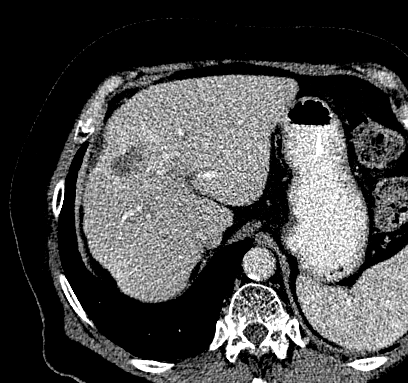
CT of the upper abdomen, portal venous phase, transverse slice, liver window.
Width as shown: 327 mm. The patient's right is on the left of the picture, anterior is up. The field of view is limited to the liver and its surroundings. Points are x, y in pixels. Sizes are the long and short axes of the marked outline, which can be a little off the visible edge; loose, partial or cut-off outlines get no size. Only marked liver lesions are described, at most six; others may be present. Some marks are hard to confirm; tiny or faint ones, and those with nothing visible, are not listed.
{"findings": "Poorly enhancing, hypoattenuating mass lesion mainly in the right lobe.", "appearance": "It is hypoattenuating to the liver parenchyma by about 40 HU (55 versus 95 HU).", "position": "(131, 162).", "impression": "Poorly enhancing, hypoattenuating mass lesion mainly in the right lobe on this slice."}